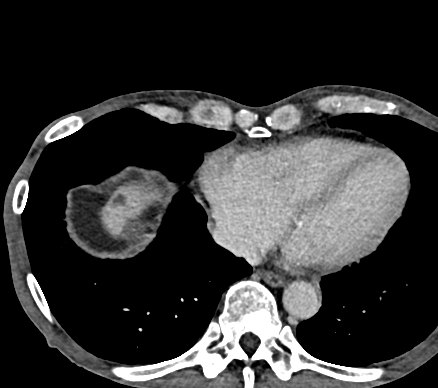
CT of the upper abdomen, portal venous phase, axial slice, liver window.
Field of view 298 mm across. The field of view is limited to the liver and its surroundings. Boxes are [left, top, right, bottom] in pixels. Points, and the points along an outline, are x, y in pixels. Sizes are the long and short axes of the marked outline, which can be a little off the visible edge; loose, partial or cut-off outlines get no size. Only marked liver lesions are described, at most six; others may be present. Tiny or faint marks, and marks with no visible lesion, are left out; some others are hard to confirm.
This slice shows two marked areas that join into one lesion outside it. (1a) Hypoattenuating, poorly enhancing part, in the right hepatic lobe, at (132, 228). This slice passes near its upper end. (1b) Poorly enhancing, hypoattenuating part in the right liver lobe, at (115, 199). It is larger on the slices below. Part 1a is hypoattenuating to the liver parenchyma by about 40 HU (55 versus 95 HU).